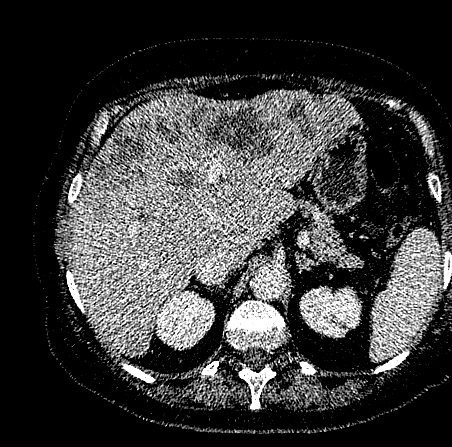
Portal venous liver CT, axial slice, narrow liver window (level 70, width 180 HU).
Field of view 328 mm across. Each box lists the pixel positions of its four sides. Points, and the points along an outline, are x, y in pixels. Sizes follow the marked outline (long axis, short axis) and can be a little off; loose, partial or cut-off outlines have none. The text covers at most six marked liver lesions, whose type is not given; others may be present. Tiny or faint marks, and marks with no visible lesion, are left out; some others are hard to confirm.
Findings: There are five marked areas on this slice; they are parts of three liver lesions. (1a) Large hypoattenuating, poorly enhancing part, mostly in the left hepatic lobe, subcapsular, at (246, 128). (1b) Hypoattenuating part, mostly in the right hepatic lobe, subcapsular, at (120, 162). (2) Hypoattenuating, poorly enhancing focal lesion, in the liver, at (183, 182). (3a) 1.8 x 1.4 cm hypoattenuating, poorly enhancing part in the left hepatic lobe, within left=286, top=99, right=305, bottom=123. (3b) Hypoattenuating, poorly enhancing part in the left hepatic lobe, at (307, 132). Part 1a measures about 55 HU against about 85 HU in the liver around it. It could be a cluster of lesions or two adjacent lesions that have merged.
Impression: Multiple liver lesions in both lobes. All are hypoattenuating to the liver.